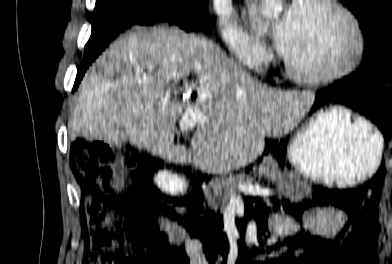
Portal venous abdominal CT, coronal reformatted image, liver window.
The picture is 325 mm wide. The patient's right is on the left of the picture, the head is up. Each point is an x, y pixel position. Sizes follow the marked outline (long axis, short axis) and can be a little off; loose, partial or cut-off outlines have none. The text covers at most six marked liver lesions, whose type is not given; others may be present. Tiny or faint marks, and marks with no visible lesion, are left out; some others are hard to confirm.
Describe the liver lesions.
A poorly enhancing, hypoattenuating lesion is seen in the liver.
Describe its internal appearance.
Its attenuation is about 50 HU; the adjacent liver is about 95 HU.
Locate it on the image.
Location on the image: (178, 85).